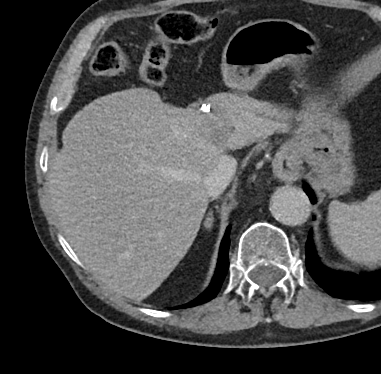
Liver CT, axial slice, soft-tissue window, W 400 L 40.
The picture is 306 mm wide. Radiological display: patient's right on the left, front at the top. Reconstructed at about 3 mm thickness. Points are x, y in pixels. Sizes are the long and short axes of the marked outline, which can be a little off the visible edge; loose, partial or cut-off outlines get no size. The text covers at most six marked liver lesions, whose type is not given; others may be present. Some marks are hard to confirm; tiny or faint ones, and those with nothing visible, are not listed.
{"findings": "This slice shows a hypoattenuating lesion in the liver, about 2.9 x 2.8 cm.", "appearance": "Its attenuation is about 55 HU; the adjacent liver is about 80 HU.", "impression": "Hypoattenuating lesion in the liver, 2.9 cm on this slice."}